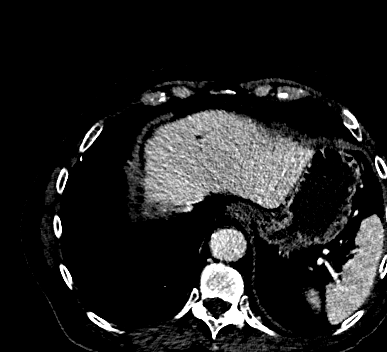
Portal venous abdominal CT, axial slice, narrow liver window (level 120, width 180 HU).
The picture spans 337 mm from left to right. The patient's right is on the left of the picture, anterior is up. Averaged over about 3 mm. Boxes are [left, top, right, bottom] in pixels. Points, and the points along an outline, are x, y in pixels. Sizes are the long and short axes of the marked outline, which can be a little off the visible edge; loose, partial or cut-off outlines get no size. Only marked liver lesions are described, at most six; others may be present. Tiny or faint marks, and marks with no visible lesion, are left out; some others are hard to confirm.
There is a hypoattenuating lesion in the liver, measuring about 0.5 cm. Its bounding box is [196, 135, 201, 139].